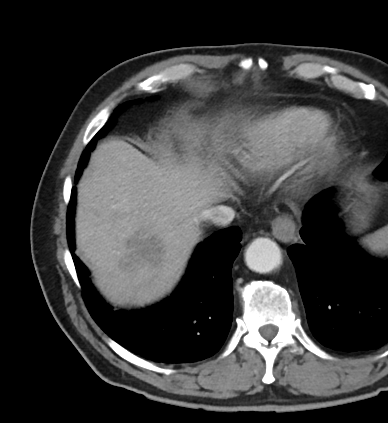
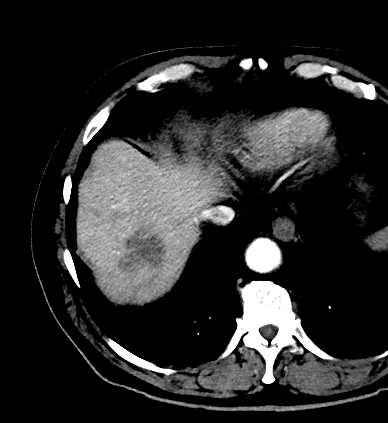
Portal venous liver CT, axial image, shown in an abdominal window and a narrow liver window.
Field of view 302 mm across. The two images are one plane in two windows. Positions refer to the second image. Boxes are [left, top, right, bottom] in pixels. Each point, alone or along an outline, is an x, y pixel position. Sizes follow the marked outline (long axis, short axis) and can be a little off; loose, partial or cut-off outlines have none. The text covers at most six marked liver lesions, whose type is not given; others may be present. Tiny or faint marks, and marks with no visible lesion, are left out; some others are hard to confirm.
There is a poorly enhancing, hypoattenuating mass in the right hepatic lobe. It is hypoattenuating to the liver parenchyma by about 30 HU (55 versus 85 HU). It lies at (144, 247).